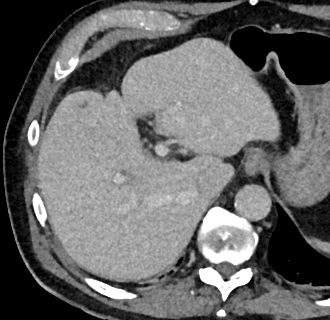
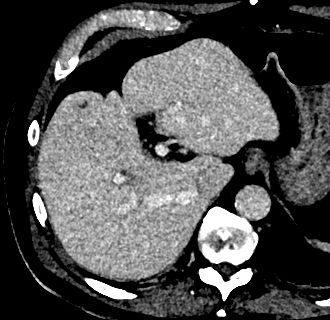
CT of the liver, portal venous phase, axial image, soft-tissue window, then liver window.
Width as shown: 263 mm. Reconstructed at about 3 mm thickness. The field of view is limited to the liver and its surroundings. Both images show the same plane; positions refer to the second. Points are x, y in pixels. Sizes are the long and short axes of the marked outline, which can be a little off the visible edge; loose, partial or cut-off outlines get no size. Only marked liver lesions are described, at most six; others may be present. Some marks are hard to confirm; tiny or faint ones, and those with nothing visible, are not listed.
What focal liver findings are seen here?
This slice shows a hypoattenuating lesion in the right lobe, anteriorly, about 9 mm.
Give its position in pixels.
It lies at (83, 103).